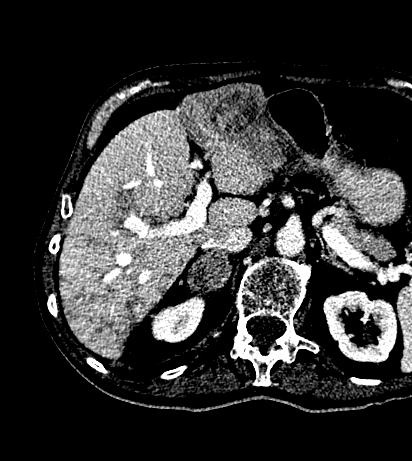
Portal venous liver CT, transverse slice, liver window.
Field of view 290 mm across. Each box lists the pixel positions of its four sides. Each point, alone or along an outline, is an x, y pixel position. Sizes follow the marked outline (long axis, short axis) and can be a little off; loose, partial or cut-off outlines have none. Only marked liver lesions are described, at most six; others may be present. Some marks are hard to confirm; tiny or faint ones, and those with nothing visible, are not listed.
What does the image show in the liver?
This slice shows five marked areas, which belong to four liver lesions. (1a) Hypoattenuating part, in the left hepatic lobe, at (237, 114). (2) 16 x 14 mm hypoattenuating focal lesion in the right hepatic lobe, outline (123, 191) (131, 191) (134, 197) (134, 204) (128, 211) (121, 210) (116, 200) (117, 195). (3) Slightly hypoattenuating lesion, in the right liver lobe, posteriorly, at (99, 327). It is larger on the slices below. (1b) Hypoattenuating part, in the left hepatic lobe, at (262, 159). (4) Hypoattenuating focal lesion in the right liver lobe, at (117, 222).
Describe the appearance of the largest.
Part 1a measures about 70 HU against about 100 HU in the liver around it. It enhances only in part, measuring from about 35 to 105 HU.